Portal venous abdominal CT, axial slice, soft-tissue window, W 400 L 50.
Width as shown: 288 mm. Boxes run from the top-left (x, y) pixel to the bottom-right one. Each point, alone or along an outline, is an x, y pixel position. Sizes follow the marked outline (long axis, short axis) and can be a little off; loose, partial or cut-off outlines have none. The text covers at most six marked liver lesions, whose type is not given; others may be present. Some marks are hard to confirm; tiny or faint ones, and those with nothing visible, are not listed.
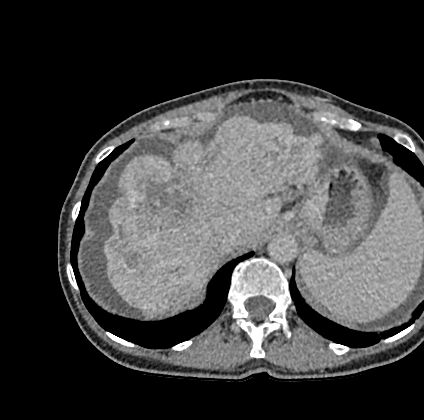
FINDINGS: This slice shows two marked liver lesions. (1) Large hypoattenuating lesion, mainly in the right lobe, at (162, 198). (2) Hypoattenuating focal lesion in the liver, at (208, 156). Lesion 1 measures about 75 HU against about 95 HU in the liver around it. It enhances only in part, measuring from about 35 to 110 HU. Its outline is notched, as when neighboring lesions touch.
Conclusion: Two liver lesions on this slice.